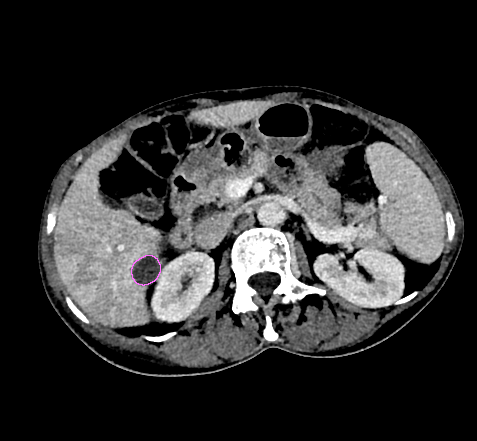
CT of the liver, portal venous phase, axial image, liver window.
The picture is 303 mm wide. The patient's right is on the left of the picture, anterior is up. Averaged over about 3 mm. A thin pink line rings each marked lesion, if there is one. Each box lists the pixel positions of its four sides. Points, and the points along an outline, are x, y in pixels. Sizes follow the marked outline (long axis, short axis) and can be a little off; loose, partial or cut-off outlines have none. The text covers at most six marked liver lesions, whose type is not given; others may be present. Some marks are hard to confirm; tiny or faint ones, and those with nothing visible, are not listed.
Description: This slice shows a round hypoattenuating lesion in the right liver lobe, about 19 x 16 mm. Its attenuation is about 25 HU; the adjacent liver is about 100 HU. It is well circumscribed.
Impression: Round hypoattenuating lesion in the right liver lobe, 1.9 cm on this slice.